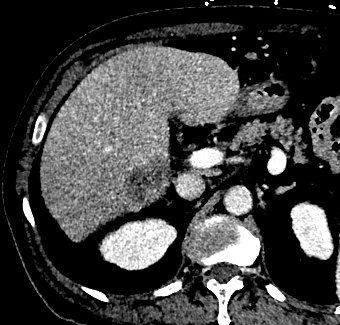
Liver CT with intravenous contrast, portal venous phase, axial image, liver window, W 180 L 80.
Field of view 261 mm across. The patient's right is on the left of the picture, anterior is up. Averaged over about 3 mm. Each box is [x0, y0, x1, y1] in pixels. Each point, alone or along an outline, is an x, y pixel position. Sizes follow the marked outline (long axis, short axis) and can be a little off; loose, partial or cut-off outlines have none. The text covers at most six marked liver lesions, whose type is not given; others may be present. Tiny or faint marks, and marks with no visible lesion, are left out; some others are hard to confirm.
Findings: Ovoid hypoattenuating, poorly enhancing mass mainly in the right lobe. This slice passes near its lower end. It measures about 50 HU against about 85 HU in the liver around it. Position: (142, 182).
Conclusion: Ovoid hypoattenuating, poorly enhancing mass mainly in the right lobe on this slice.